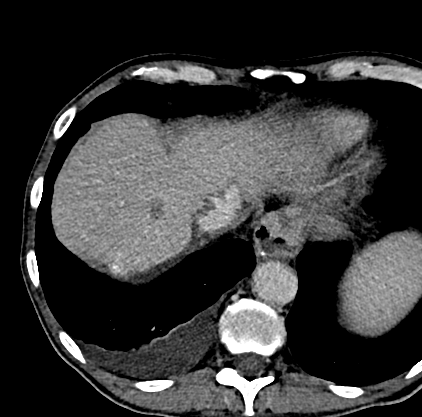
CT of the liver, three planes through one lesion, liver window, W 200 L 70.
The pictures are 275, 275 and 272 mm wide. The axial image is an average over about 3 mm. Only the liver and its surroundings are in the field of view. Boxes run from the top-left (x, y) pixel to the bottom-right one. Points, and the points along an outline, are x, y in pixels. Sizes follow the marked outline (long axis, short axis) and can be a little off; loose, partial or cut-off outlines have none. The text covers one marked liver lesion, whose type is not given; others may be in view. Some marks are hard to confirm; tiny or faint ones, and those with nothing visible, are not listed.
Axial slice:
An ovoid hypoattenuating focal lesion is seen in the liver; it measures about 12 by 9 mm on this slice. It is hypoattenuating to the liver parenchyma by about 30 HU (55 versus 85 HU). Outline: 154,201 159,201 162,204 162,214 157,218 153,217 150,213 150,205.
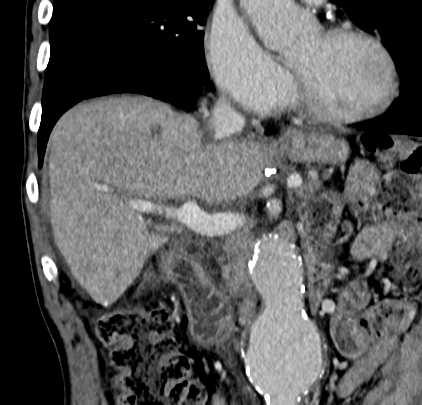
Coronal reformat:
10 by 9 mm. Its edge follows 155,124 159,124 162,127 162,134 157,138 151,137 150,135 150,129.
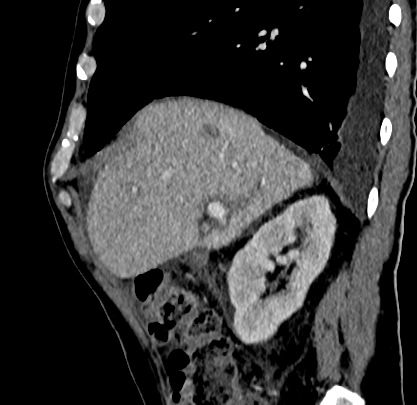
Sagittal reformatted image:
12 by 10 mm. Its outline runs through 204,124 210,124 211,126 216,127 218,132 217,137 204,137 201,134.
Summary: The lesion spans 8 mm transverse, 12 mm anteroposterior and 10 mm craniocaudal, volume about 0.54 mL.